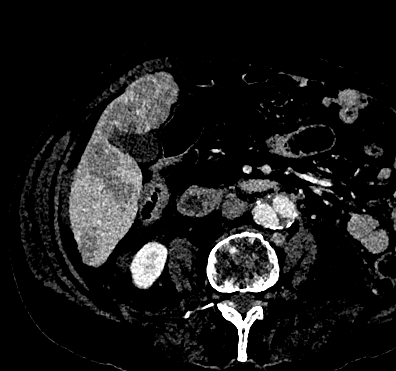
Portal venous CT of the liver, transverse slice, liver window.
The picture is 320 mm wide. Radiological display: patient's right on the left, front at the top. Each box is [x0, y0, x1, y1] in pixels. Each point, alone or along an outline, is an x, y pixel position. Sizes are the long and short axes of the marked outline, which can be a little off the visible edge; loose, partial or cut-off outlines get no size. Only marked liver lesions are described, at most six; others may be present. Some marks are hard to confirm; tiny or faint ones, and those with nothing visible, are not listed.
{"findings": "One marked liver lesion appears as three separate parts on this slice. (1a) Large hypoattenuating part, in the liver, subcapsular, at (143, 108). This slice passes near its lower end. (1b) Hypoattenuating part in the right hepatic lobe, at (100, 161). It is larger on the slices above. (1c) Hypoattenuating part, in the right hepatic lobe, subcapsular, at (89, 243). This slice passes near its lower end.", "appearance": "Part 1a's attenuation is about 70 HU; the adjacent liver is about 100 HU."}